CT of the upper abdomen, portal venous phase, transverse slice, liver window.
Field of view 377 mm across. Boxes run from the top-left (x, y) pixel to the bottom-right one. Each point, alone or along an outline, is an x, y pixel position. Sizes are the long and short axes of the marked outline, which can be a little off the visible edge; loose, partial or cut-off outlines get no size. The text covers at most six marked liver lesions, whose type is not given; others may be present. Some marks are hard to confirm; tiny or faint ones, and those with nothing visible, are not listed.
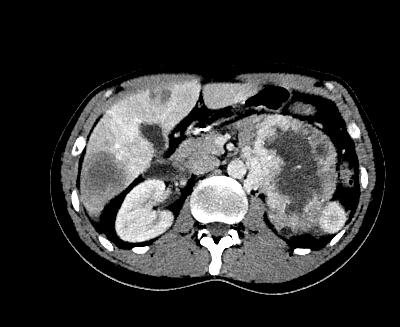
Two focal liver lesions are marked on this slice. (1) 44 by 42 mm hypoattenuating, poorly enhancing mass in the right lobe, abutting the liver capsule, outline 98,151 110,153 114,157 115,160 122,166 125,179 123,183 115,189 101,194 93,195 88,194 83,189 82,187 82,174 84,169 84,163 87,155 91,152. (2) Hypoattenuating lesion, in the liver, at (160, 95). Lesion 1's attenuation is about 50 HU; the adjacent liver is about 85 HU.